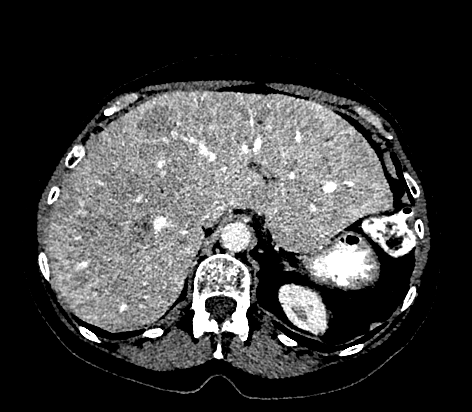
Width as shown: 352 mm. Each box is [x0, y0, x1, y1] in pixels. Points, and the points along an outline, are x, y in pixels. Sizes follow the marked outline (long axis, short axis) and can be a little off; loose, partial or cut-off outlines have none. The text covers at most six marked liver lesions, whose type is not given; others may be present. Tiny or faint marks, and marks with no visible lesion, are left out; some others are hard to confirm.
CT of the liver with intravenous contrast, portal venous phase, transverse slice, liver window.
On this image: Three marked liver lesions are seen on this slice. (1) Round mildly hypoattenuating lesion, 2.8 x 2.4 cm, in the liver, within [138, 105, 175, 137]. (2) Hypoattenuating lesion in the right lobe, at (141, 231). (3) 0.5 cm hypoattenuating lesion in the left lobe, within [257, 119, 262, 124]. At this size, lesion 3 is too small to characterize. Lesion 1 is hypoattenuating to the liver parenchyma by about 15 HU (85 versus 100 HU).
Summary: Three liver lesions in both lobes on this slice. All are hypoattenuating to the liver.